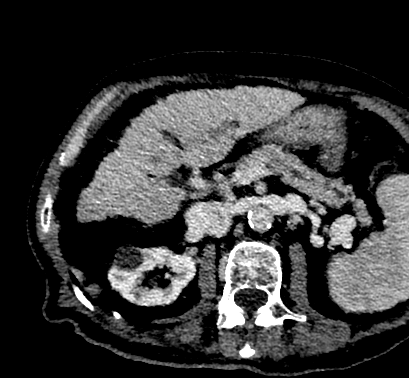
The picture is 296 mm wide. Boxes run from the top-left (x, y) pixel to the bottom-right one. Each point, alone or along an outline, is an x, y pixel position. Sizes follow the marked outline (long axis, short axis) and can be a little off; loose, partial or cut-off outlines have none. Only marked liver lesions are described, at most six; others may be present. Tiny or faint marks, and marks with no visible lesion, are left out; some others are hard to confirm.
Portal venous abdominal CT, axial slice, liver window, W 180 L 80.
- Findings: A hypoattenuating focal lesion is seen in the left liver lobe.
- Appearance: It measures about 65 HU against about 100 HU in the liver around it.
- Position: It lies at (231, 125).
- Impression: Hypoattenuating focal lesion in the left liver lobe on this slice.